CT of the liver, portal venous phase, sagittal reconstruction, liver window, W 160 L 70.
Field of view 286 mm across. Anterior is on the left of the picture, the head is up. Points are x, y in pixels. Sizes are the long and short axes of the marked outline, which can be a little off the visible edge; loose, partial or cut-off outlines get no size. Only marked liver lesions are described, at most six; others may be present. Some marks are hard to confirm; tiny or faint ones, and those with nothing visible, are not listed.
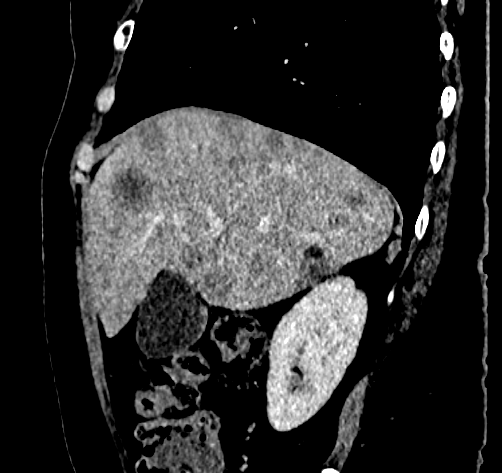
{"findings": "This plane shows at least eight marked areas, which belong to at least five liver lesions. (1a) Round hypoattenuating, poorly enhancing part, 2.6 x 2.3 cm, in the liver, at (131, 188). (2) 2.2 x 1.9 cm rounded hypoattenuating lesion in the right liver lobe, at (314, 267). (3a) Faintly hypoattenuating part, in the right lobe, at (261, 262). (3b) Hypoattenuating part, 1.8 x 1.5 cm, in the right hepatic lobe, at (218, 288). (1b) Hypoattenuating part, 1.7 x 1.5 cm, in the liver, at (151, 136). (3c) Round hypoattenuating part, 1.2 x 1.1 cm, in the right hepatic lobe, at (192, 260).", "appearance": "Part 1a is hypoattenuating to the liver parenchyma by about 40 HU (45 versus 85 HU).", "impression": "Multiple liver lesions. All are hypoattenuating to the liver."}